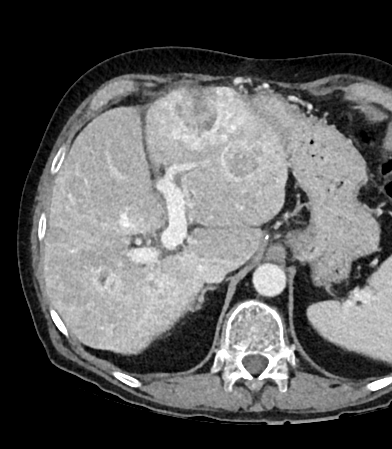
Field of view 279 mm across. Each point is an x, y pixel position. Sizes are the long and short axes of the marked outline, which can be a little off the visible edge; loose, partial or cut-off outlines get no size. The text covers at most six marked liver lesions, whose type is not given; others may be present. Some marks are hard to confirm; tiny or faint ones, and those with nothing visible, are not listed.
CT of the upper abdomen, axial slice, soft-tissue window, W 400 L 50.
Description: At least three marked liver lesions are seen on this slice. (1) Hypoattenuating lesion, 3.3 x 3.1 cm, in the left hepatic lobe, at (197, 110). (2) Hypoattenuating focal lesion, 2.6 x 2.0 cm, in the left hepatic lobe, at (241, 161). (3) 1.0 x 0.8 cm hypoattenuating focal lesion in the right hepatic lobe, at (103, 277). Lesion 1's attenuation is about 115 HU; the adjacent liver is about 150 HU. It is heterogeneous, ranging from about 70 to 145 HU.
IMPRESSION: Multiple liver lesions in both lobes, up to 3.3 cm here. All are hypoattenuating to the liver.